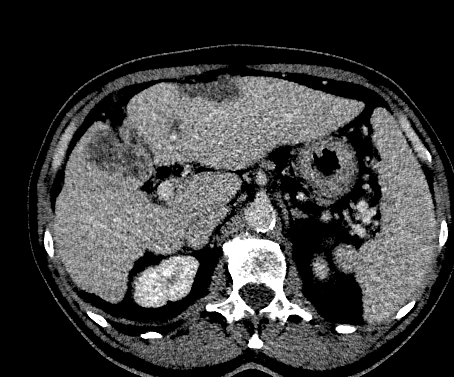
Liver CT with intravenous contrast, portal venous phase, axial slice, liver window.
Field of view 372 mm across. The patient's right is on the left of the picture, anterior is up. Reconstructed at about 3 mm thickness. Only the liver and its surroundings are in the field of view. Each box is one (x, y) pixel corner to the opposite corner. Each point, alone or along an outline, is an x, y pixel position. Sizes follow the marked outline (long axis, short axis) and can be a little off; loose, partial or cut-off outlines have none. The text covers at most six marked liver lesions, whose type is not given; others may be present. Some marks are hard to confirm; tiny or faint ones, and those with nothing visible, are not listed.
FINDINGS: One marked liver lesion appears as two separate parts on this slice. (1a) 61 by 39 mm hypoattenuating part in the right hepatic lobe, within (85, 124) to (150, 178). (1b) Hypoattenuating, poorly enhancing part, 49 by 22 mm, mainly in the left lobe, abutting the liver capsule, within (180, 76) to (238, 102). Part 1a is hypoattenuating to the liver parenchyma by about 35 HU (60 versus 95 HU).